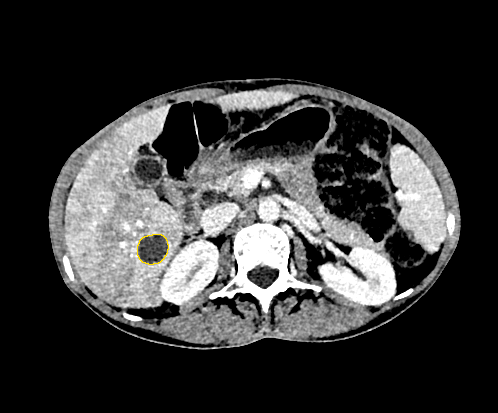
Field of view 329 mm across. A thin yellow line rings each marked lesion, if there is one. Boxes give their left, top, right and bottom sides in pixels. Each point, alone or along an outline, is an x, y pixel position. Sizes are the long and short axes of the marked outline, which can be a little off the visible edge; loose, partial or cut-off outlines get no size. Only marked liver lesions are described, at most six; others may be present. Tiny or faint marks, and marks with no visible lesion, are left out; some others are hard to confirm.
Portal venous liver CT, axial image, liver window.
FINDINGS: A hypoattenuating lesion is seen in the right liver lobe; it measures about 21 by 19 mm on this slice. Its attenuation is about 25 HU; the adjacent liver is about 95 HU. It is well circumscribed.
IMPRESSION: Hypoattenuating lesion, 2.1 cm, in the right liver lobe.